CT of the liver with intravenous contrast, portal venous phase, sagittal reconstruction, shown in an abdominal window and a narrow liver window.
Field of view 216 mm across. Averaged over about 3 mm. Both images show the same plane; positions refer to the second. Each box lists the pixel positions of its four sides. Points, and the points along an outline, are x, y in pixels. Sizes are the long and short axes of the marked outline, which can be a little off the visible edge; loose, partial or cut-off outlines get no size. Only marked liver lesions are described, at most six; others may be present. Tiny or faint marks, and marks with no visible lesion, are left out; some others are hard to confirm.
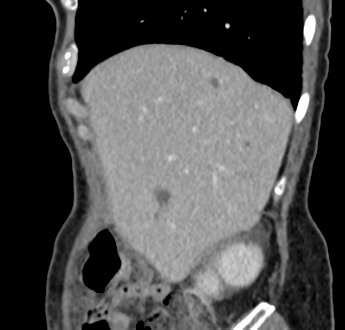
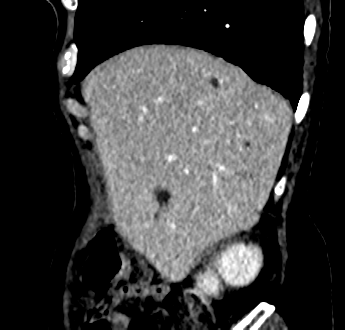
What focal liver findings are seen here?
There are four marked areas on this plane; they are parts of three liver lesions. (1a) Hypoattenuating part, 1.3 x 1.1 cm, in the right hepatic lobe, within left=154, top=187, right=170, bottom=207. (2) Hypoattenuating lesion, 0.6 cm, in the right liver lobe, within left=210, top=78, right=218, bottom=85. (1b) 0.5 cm hypoattenuating part in the right hepatic lobe, within left=154, top=211, right=160, bottom=218. (3) 0.3 cm hypoattenuating lesion in the right liver lobe, posteriorly, within left=246, top=142, right=248, bottom=145. At this size, lesions 2 and 3 are too small to characterize.
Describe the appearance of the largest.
Part 1a is hypoattenuating to the liver parenchyma by about 70 HU (35 versus 105 HU). It is well circumscribed.